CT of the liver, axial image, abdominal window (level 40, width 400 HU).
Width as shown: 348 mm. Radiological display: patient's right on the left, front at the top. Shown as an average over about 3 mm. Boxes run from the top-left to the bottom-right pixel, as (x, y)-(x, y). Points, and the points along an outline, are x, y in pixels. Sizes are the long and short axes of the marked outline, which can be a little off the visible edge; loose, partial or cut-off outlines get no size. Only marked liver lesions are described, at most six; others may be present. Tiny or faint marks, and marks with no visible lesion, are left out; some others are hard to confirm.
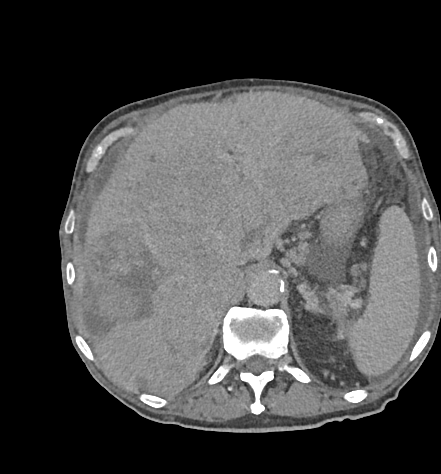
This slice shows at least three marked liver lesions. (1) Large heterogeneous lesion in the right liver lobe, at (155, 344). (2) Hypoattenuating lesion, in the liver, at (253, 236). (3) Hypoattenuating focal lesion in the left hepatic lobe, at (317, 156). This slice passes near its upper end.